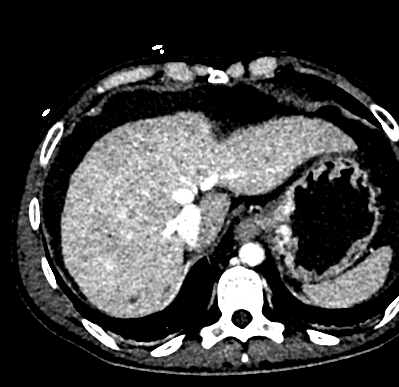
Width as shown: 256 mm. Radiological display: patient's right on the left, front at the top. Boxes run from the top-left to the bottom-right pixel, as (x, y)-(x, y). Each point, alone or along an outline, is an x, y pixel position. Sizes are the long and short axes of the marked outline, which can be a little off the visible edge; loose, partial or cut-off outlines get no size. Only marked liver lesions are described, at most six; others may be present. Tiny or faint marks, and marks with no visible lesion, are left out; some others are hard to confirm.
Portal venous liver CT, axial image, narrow liver window (level 100, width 150 HU).
Hypoattenuating lesion in the right lobe, posteriorly, about 5 mm. At this size it is too small to characterize. Its edge follows (130, 297) (134, 297) (136, 299) (135, 302) (131, 303) (129, 301).